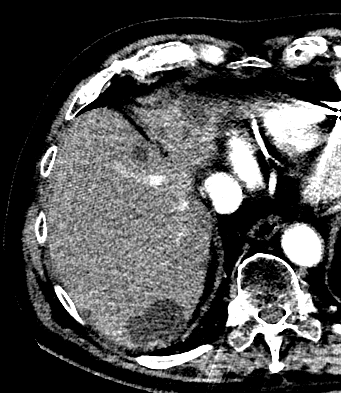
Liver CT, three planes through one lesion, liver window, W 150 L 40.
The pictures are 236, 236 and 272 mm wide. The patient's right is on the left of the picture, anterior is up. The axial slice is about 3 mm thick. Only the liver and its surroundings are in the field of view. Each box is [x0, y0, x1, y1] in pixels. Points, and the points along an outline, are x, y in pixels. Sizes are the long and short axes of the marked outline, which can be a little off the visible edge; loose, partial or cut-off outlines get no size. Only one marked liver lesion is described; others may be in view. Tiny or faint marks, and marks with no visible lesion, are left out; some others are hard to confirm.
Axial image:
This slice shows an oval hypoattenuating lesion in the right liver lobe, toward the back, about 4.1 x 2.8 cm. It measures about 10 HU against about 45 HU in the liver around it. Its bounding box is [126, 299, 181, 344].
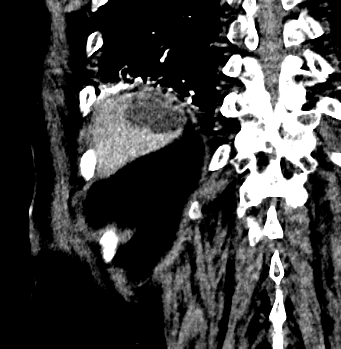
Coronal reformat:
3.9 x 2.7 cm. Its bounding box is [126, 93, 183, 132].
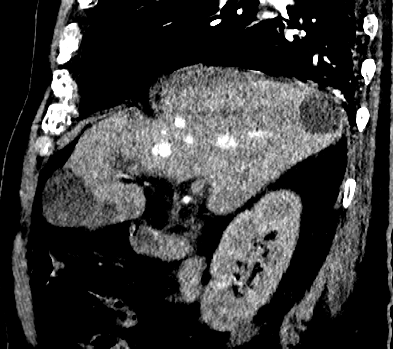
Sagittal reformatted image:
3.1 x 2.9 cm. Its bounding box is [300, 94, 340, 134].
Impression: The lesion is 4.1 x 3.2 x 2.9 cm in extent (transverse x anteroposterior x craniocaudal), about 15 mL.